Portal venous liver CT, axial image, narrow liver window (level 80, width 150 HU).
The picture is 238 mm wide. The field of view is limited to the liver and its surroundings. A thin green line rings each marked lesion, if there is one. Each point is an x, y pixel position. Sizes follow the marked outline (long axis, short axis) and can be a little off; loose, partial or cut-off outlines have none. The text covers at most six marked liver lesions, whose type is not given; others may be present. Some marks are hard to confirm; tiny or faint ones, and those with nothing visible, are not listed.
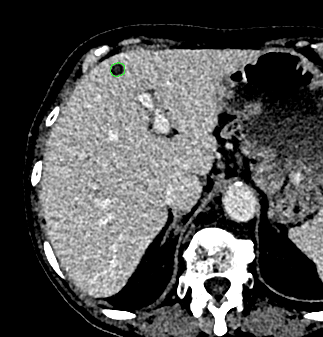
FINDINGS: There is a rounded hypoattenuating lesion in the liver, measuring about 10 x 9 mm. It measures about 25 HU against about 105 HU in the liver around it. It is well defined.
IMPRESSION: Rounded hypoattenuating lesion in the liver, up to 1.0 cm here.